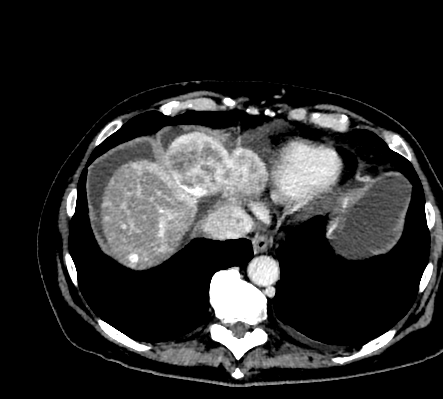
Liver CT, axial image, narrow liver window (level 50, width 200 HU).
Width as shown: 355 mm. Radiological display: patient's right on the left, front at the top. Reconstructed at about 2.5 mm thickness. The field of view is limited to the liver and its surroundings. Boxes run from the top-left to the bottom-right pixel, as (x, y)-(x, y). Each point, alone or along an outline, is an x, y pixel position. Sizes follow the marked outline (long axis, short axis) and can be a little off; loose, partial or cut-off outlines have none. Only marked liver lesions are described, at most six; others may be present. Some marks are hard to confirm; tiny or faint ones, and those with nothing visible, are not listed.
{"findings": "This slice shows at least two marked liver lesions. (1) Large lobulated hyperattenuating lesion mostly in the left hepatic lobe, at (195, 159). (2) 7 mm hyperattenuating focal lesion in the right hepatic lobe, posteriorly, within (130, 255)-(137, 262). Lesion 2 is too small to characterize.", "appearance": "Lesion 1 measures about 85 HU against about 55 HU in the liver around it. Its attenuation is heterogeneous, from about 55 to 115 HU. It could be a cluster of lesions or two adjacent lesions that have merged.", "impression": "Multiple liver lesions in both lobes."}